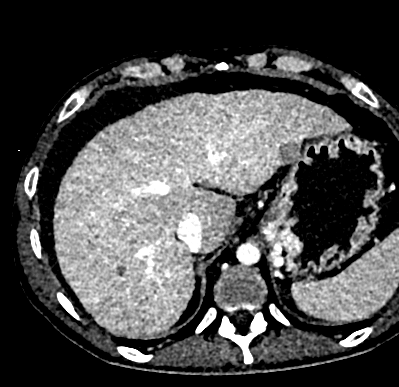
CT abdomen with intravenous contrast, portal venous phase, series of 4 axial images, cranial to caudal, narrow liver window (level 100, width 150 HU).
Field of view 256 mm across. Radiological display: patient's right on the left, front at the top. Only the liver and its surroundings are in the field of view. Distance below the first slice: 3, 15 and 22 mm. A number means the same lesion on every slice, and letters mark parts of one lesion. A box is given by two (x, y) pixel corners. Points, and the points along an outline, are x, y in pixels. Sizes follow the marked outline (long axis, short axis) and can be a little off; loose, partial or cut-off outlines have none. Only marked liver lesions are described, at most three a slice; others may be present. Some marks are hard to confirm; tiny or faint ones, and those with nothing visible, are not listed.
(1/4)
Two focal liver lesions are marked on this slice. (1) 1.4 x 1.2 cm hypoattenuating lesion in the left hepatic lobe, within (279, 142)-(297, 161). (2) 0.6 cm hypoattenuating lesion in the right lobe, toward the back, within (117, 266)-(124, 274). At this size, lesion 2 is too small to characterize. Lesion 1's attenuation is about 100 HU; the adjacent liver is about 130 HU.
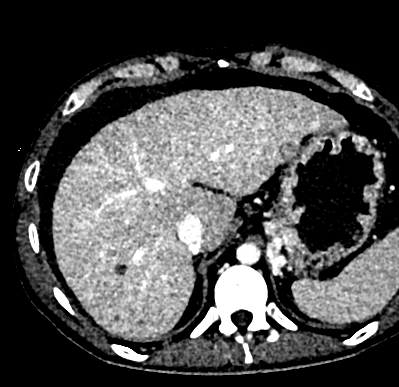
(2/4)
At least two marked liver lesions are seen on this slice. (1) Rounded faintly hypoattenuating lesion, 1.2 x 1.2 cm, in the left lobe, within (279, 142)-(297, 159). (2) 0.8 cm hypoattenuating lesion in the right lobe, toward the back, within (115, 264)-(126, 274). Lesion 2 is too small to characterize. Lesion 1 measures about 110 HU against about 125 HU in the liver around it.
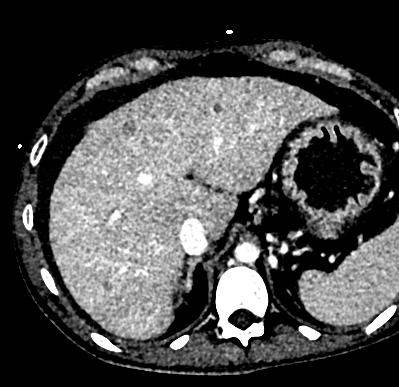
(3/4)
Two focal liver lesions are marked on this slice. (3) Hypoattenuating lesion, 0.8 cm, in the liver, within (123, 122)-(134, 133). (4) Hypoattenuating lesion, 0.6 cm, in the left liver lobe, within (213, 104)-(220, 112). At this size, both are too small to characterize.
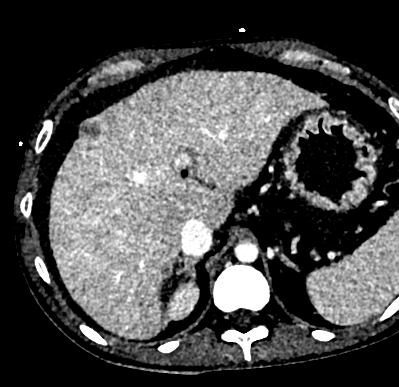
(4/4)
Two marked liver lesions are seen on this slice. (5) Rounded hypoattenuating lesion, 1.2 x 1.0 cm, in the right liver lobe, anteriorly, within (82, 122)-(99, 137). (6) Hypoattenuating lesion, 0.4 cm, in the right hepatic lobe, toward the back, within (162, 267)-(167, 271). Lesion 6 is too small to characterize. Lesion 5 is hypoattenuating to the liver parenchyma by about 40 HU (80 versus 120 HU).
Conclusion: These slices show six marked liver lesions in both lobes. The largest spans 12 mm transverse, 13 mm anteroposterior and 12 mm craniocaudal, volume about 1 mL.